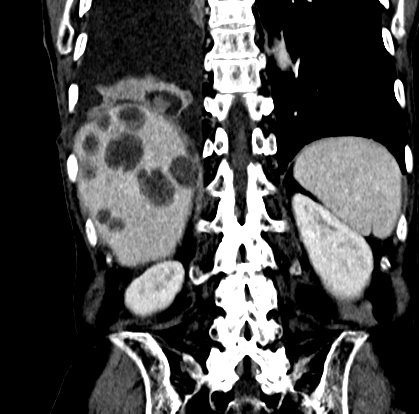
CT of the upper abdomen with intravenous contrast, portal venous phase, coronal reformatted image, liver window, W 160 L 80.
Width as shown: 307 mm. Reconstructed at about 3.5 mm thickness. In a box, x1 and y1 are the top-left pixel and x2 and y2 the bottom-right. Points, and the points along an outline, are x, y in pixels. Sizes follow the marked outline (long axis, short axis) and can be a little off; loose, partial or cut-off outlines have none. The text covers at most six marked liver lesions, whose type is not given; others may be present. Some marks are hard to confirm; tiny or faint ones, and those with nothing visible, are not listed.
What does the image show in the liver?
Two marked liver lesions are seen on this plane. (1) Large hypoattenuating mass, in the right liver lobe, at (123, 151). (2) 2.3 x 1.2 cm hypoattenuating, poorly enhancing focal lesion in the right lobe, outline 100,209 108,209 112,217 121,218 124,223 124,227 122,230 112,231 109,230 106,224 98,222 96,219 96,214.
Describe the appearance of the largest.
Lesion 1's attenuation is about 45 HU; the adjacent liver is about 100 HU. It enhances only in part, measuring from about 25 to 90 HU. It could be a cluster of lesions or two adjacent lesions that have merged.